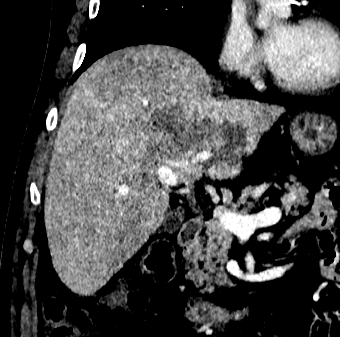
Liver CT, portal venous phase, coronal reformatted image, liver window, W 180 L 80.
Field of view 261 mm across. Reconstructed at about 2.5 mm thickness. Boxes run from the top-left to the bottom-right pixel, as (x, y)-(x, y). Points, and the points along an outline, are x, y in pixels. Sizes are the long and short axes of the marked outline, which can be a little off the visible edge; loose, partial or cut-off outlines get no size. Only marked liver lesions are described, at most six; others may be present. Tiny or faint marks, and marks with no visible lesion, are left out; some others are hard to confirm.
Large hypoattenuating lesion in the liver. It measures about 65 HU against about 95 HU in the liver around it. It enhances only in part, measuring from about 35 to 100 HU. Its outline is notched, as when neighboring lesions touch. It lies at (176, 136).